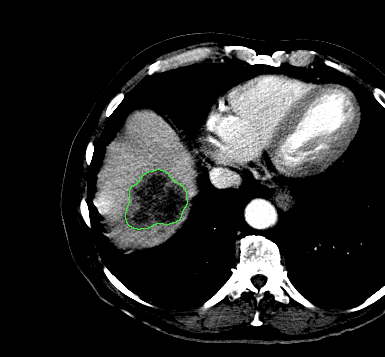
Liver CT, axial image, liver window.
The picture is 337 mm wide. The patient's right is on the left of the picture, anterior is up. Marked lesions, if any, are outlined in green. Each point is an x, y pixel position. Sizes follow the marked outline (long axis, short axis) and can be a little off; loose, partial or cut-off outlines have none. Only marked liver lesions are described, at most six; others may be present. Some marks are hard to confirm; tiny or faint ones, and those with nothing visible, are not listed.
- Findings: A rounded hypoattenuating lesion is seen in the right hepatic lobe; it measures about 57 x 49 mm on this slice.
- Appearance: Its attenuation is about 40 HU; the adjacent liver is about 105 HU.
- Impression: Rounded hypoattenuating lesion in the right hepatic lobe, up to 5.7 cm here.